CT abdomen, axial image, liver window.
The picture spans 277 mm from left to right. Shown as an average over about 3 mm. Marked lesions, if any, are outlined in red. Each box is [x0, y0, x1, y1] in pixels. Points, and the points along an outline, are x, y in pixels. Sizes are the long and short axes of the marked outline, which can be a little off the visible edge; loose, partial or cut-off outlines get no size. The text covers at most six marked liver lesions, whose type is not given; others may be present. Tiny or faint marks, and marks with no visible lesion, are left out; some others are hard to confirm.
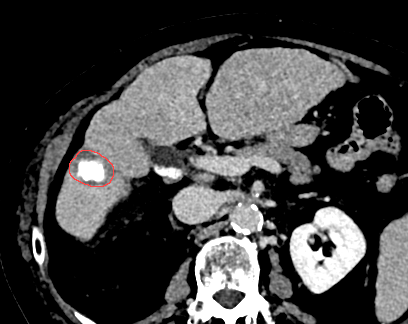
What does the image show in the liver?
Oval heterogeneous mass in the right liver lobe, subcapsular, about 3.0 x 2.2 cm.
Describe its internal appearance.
It contains markedly hyperattenuating material (over 300 HU) at (89, 171).